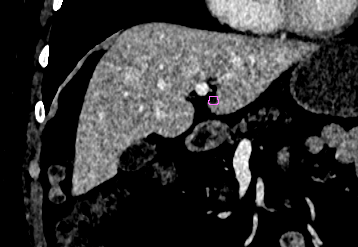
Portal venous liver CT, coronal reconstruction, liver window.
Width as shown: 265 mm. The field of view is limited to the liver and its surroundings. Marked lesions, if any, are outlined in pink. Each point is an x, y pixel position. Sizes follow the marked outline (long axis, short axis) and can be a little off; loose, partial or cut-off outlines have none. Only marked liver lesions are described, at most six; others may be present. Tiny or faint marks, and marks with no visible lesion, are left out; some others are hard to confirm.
Findings: There is a hypoattenuating lesion in the left liver lobe, subcapsular, measuring about 7 mm. It is too small to characterize.
Impression: Hypoattenuating lesion in the left liver lobe, up to 7 mm here.